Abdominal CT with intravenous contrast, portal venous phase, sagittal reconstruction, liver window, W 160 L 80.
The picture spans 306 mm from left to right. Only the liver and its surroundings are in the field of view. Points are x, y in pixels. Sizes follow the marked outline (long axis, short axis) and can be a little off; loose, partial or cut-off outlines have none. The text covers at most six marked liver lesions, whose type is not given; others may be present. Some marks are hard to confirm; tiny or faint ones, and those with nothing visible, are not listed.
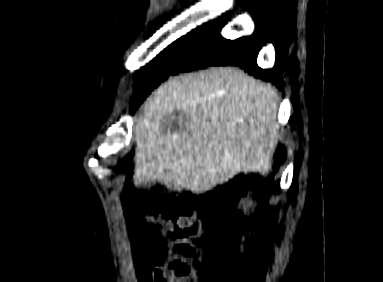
FINDINGS: A round hypoattenuating lesion is seen in the right liver lobe; it measures about 2.6 x 2.2 cm on this plane. Its attenuation is about 75 HU; the adjacent liver is about 105 HU.
IMPRESSION: Round hypoattenuating lesion in the right liver lobe, 2.6 cm on this plane.